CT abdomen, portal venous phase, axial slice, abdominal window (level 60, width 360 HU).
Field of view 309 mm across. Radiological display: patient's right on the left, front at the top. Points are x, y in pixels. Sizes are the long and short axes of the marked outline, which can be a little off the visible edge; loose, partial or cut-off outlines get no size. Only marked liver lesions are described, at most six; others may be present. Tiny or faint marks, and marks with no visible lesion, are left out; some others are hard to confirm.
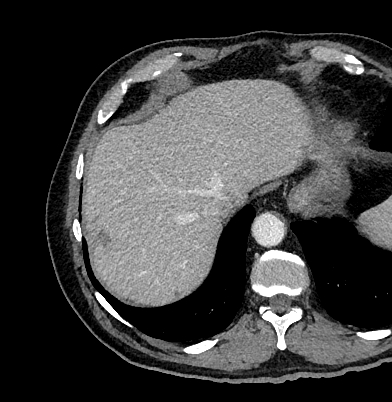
{"findings": "This slice shows a hypoattenuating lesion in the right lobe. It is larger on the slices below.", "appearance": "It measures about 65 HU against about 100 HU in the liver around it.", "position": "(97, 238).", "impression": "Hypoattenuating lesion in the right lobe on this slice."}